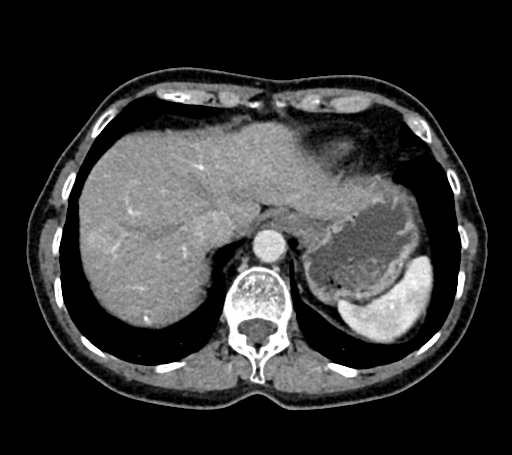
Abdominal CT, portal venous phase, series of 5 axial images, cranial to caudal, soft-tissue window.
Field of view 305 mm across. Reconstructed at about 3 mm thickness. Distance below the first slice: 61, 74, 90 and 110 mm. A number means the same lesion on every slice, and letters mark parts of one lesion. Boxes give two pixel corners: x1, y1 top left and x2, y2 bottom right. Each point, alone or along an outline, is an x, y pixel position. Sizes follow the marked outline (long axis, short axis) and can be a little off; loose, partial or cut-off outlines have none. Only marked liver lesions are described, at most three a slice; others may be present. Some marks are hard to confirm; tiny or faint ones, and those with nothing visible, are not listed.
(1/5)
(1) This slice shows a hyperattenuating focal lesion in the right liver lobe. It is hyperattenuating to the liver parenchyma by about 20 HU (110 versus 90 HU). Position: (106, 239).
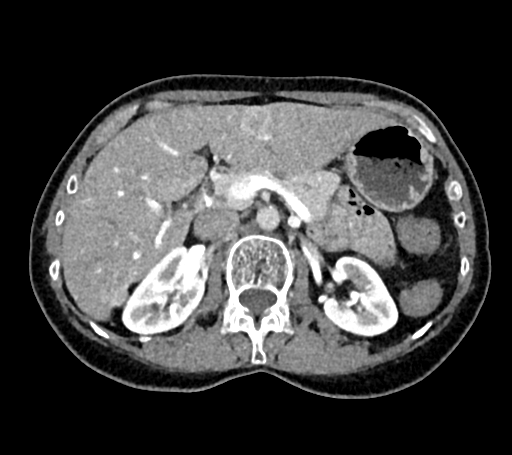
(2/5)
(2) A nearly isoattenuating lesion is seen in the left lobe. Its attenuation is about 115 HU; the adjacent liver is about 110 HU. It lies at (256, 118).
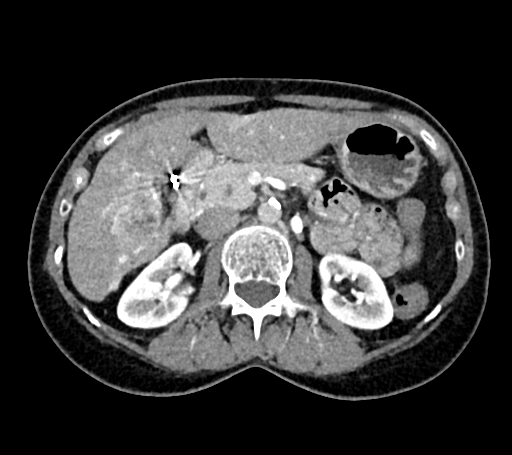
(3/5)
(3) A mass with heterogeneous contrast enhancement is seen in the right lobe. It ranges from about 70 to 160 HU. It lies at (136, 212).
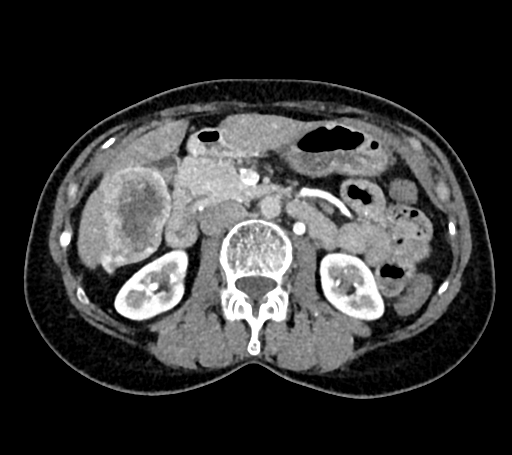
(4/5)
(3) A heterogeneously enhancing lesion is seen in the right lobe. It enhances only in part, measuring from about 30 to 145 HU. It lies at (133, 201).
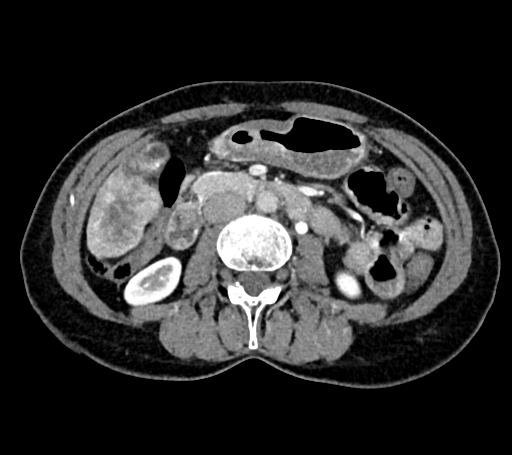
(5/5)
(3) This slice shows an oval lesion with heterogeneous enhancement in the right liver lobe, about 42 by 28 mm. It ranges from about 45 to 140 HU. It lies within x1=101 y1=180 x2=153 y2=246.
IMPRESSION: The scan holds three marked liver lesions in both lobes.